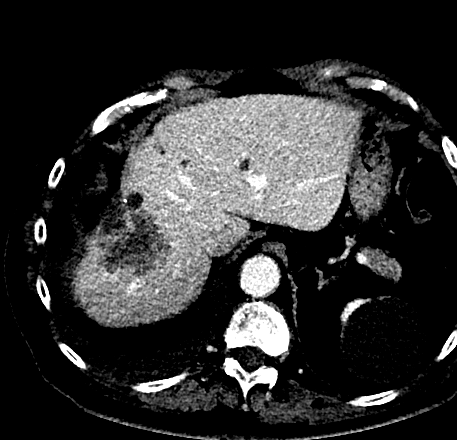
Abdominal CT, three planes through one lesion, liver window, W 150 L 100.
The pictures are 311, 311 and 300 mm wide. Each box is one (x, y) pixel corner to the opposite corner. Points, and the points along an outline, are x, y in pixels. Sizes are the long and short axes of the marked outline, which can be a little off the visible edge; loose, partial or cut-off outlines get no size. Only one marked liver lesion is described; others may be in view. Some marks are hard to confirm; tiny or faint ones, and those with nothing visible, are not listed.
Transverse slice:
This slice shows a hypoattenuating lesion mostly in the right hepatic lobe. Its attenuation is about 70 HU; the adjacent liver is about 120 HU. Its attenuation is heterogeneous, from about 35 to 105 HU. Location on the image: (132, 245).
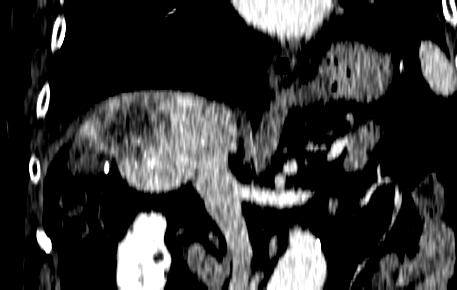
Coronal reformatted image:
50 by 47 mm. Its edge follows 118,95 157,95 162,109 168,114 168,131 165,138 160,139 158,146 148,149 140,160 137,157 121,157 116,149 104,146 99,138 99,114 106,103 112,103.
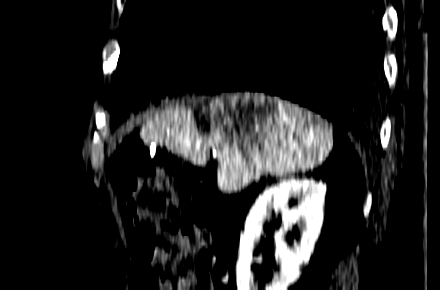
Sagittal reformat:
It lies at (245, 121).
Conclusion: Hypoattenuating lesion mostly in the right hepatic lobe.